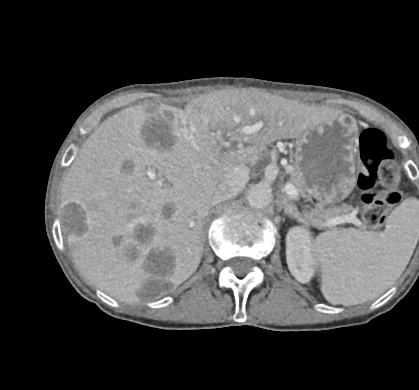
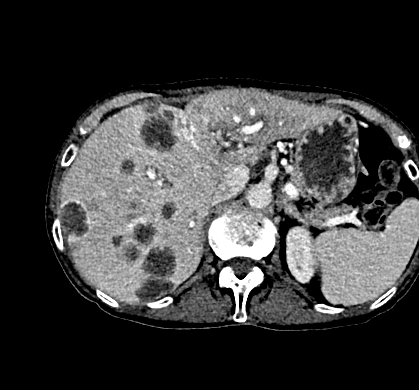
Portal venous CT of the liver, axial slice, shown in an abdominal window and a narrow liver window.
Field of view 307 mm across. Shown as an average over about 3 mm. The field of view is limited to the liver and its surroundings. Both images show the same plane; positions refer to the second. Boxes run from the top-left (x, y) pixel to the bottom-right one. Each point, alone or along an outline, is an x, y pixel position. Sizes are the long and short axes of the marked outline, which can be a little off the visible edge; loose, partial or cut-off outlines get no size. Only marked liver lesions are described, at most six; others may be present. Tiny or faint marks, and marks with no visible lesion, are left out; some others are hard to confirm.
Description: This slice shows eight marked areas, which belong to four liver lesions. (1a) Hypoattenuating part, 45 by 25 mm overall, in the right lobe, posteriorly, within (137, 247) to (175, 302). (2) Hypoattenuating, poorly enhancing lesion, 37 by 26 mm, in the liver, within (141, 103) to (175, 151). (1b) Poorly enhancing, hypoattenuating part, 31 by 16 mm overall, in the right lobe, outline 139,223 149,224 152,226 154,229 154,234 148,244 137,246 140,252 140,257 136,260 130,261 126,258 124,252 126,246 136,243 133,237 133,229 135,225. (1c) Ovoid hypoattenuating, poorly enhancing part, 24 by 17 mm, in the right liver lobe, within (62, 203) to (86, 234). (3) 12 by 10 mm hypoattenuating lesion in the right liver lobe, within (161, 203) to (175, 218). (4) 11 by 10 mm rounded poorly enhancing, hypoattenuating lesion in the right lobe, within (121, 160) to (133, 173). Part 1a measures about 40 HU against about 100 HU in the liver around it. It may consist of adjoining lesions. It is well defined.
Impression: Multiple liver lesions, up to 4.5 cm here. All are hypoattenuating to the liver.